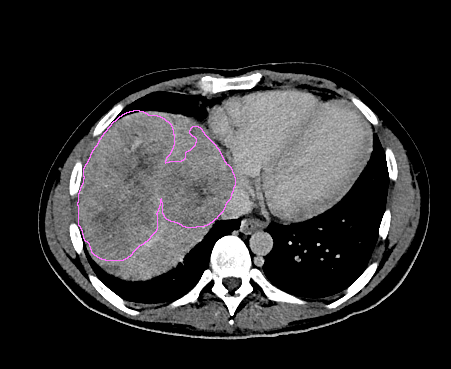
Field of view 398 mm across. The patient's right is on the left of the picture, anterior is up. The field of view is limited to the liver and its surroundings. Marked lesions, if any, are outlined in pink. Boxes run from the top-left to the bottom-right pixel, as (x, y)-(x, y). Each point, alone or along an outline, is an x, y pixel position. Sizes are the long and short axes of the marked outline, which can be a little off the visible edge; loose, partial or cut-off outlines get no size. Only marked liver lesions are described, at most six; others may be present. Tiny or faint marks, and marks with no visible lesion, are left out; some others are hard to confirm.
Abdominal CT, transverse slice, narrow liver window (level 70, width 180 HU).
A heterogeneous lesion is seen in the liver; it measures about 145 x 124 mm overall on this slice. It may consist of adjoining lesions.